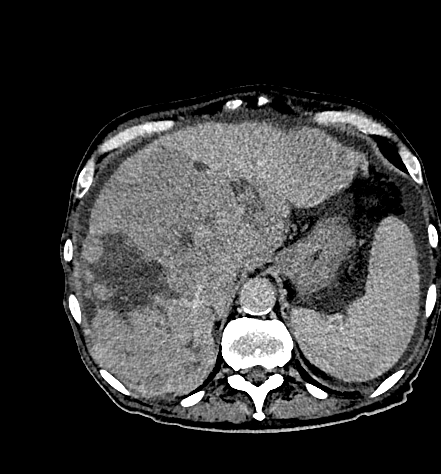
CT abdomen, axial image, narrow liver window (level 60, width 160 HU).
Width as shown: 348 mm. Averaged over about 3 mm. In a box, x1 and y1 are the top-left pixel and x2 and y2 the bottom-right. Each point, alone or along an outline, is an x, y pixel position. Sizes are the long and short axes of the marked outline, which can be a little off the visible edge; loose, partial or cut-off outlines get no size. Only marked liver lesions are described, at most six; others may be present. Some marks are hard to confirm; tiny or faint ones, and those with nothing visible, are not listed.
Findings: Oval heterogeneous mass lesion mainly in the right lobe, about 139 x 88 mm. Outline: 118,232 125,234 146,258 163,265 169,273 170,283 177,290 187,291 181,296 194,316 200,340 200,360 190,381 174,393 149,395 139,392 118,371 98,366 93,356 88,315 83,308 80,293 83,251 92,238.
IMPRESSION: Oval heterogeneous mass lesion mainly in the right lobe, 13.9 cm on this slice.